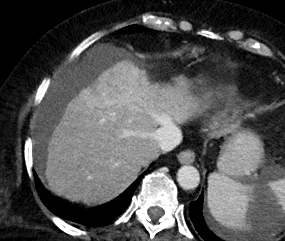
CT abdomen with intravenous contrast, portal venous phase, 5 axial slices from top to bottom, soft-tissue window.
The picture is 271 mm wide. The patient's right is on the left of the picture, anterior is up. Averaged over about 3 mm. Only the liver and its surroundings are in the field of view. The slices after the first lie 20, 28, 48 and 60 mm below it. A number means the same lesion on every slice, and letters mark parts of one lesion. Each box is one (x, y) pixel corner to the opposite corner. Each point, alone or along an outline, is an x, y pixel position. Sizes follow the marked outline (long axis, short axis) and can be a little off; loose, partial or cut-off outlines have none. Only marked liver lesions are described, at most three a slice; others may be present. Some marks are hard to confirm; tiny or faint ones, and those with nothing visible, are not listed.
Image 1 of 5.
(1) This slice shows a large faintly hyperattenuating mass lesion in the liver. It measures about 95 HU against about 85 HU in the liver around it. It lies at (114, 87).
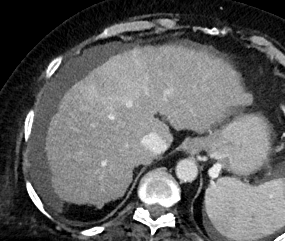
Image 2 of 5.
(1) A large slightly hyperattenuating mass is seen in the liver. It measures about 100 HU against about 85 HU in the liver around it. It lies at (119, 82).
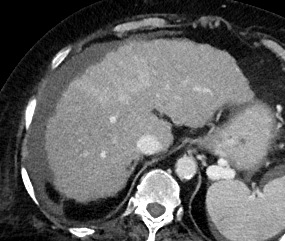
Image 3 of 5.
(1) There is an ovoid faintly hyperattenuating lesion in the liver, measuring about 7.2 x 4.7 cm. It is hyperattenuating to the liver parenchyma by about 15 HU (100 versus 85 HU). It lies within (74, 47) to (148, 101).
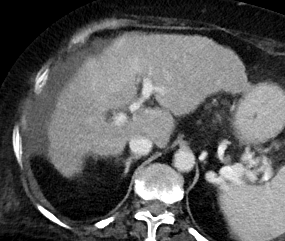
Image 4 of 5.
(1) Faintly hyperattenuating lesion in the liver. Its attenuation is about 100 HU; the adjacent liver is about 85 HU. Position: (107, 79).
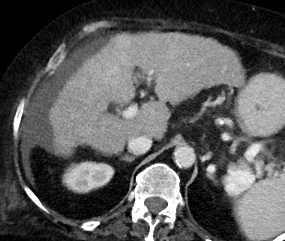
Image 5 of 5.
(1) A faintly hyperattenuating mass is seen in the liver. It is larger on the slices above. It is hyperattenuating to the liver parenchyma by about 10 HU (100 versus 90 HU). Position: (104, 66).
Conclusion: One liver lesion is marked in the scan.